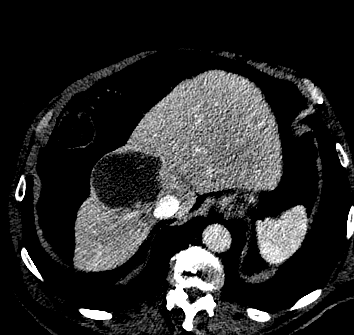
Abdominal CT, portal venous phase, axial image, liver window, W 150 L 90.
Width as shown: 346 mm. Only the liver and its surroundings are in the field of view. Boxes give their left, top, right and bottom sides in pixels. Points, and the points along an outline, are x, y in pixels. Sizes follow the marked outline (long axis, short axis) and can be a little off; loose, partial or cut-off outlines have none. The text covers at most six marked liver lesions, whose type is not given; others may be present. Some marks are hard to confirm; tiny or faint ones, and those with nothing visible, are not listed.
- Findings: This slice shows a hypoattenuating lesion in the liver, subcapsular, about 72 by 56 mm.
- Appearance: It measures about 20 HU against about 95 HU in the liver around it.
- Position: left=92, top=152, right=161, bottom=208.
- Impression: Hypoattenuating lesion in the liver, up to 7.2 cm here.